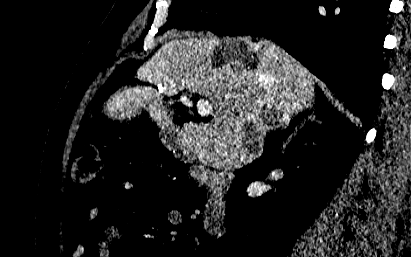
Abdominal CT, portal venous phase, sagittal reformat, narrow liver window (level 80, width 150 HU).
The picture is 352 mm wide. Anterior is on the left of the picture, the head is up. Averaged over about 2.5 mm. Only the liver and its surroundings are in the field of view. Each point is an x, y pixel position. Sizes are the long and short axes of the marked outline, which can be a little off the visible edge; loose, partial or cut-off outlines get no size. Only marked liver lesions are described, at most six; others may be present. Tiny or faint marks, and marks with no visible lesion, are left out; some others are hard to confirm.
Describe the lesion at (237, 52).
Lobulated poorly enhancing, hypoattenuating mass lesion in the liver, subcapsular, about 52 by 31 mm overall. It is hypoattenuating to the liver parenchyma by about 45 HU (45 versus 90 HU). It could be a cluster of lesions or two adjacent lesions that have merged.
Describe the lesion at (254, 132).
Poorly enhancing, hypoattenuating mass in the liver, subcapsular, about 47 by 22 mm overall. It measures about 50 HU against about 85 HU in the liver around it. Its outline is notched, as when neighboring lesions touch.